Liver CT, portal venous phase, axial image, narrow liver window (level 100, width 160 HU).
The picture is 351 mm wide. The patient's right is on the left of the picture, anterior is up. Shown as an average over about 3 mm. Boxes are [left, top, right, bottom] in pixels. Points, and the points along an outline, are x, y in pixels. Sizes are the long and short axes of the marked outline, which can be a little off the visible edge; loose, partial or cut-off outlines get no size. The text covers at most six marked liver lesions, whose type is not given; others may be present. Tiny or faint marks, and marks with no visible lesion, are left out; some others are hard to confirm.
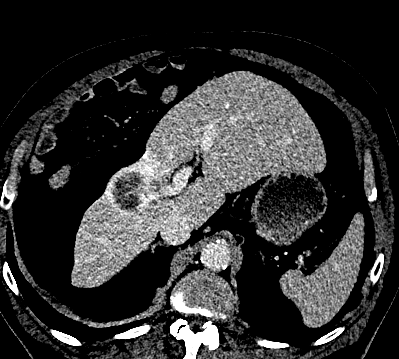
FINDINGS: A hypoattenuating mass is seen in the liver. It measures about 80 HU against about 125 HU in the liver around it. It shows heterogeneous contrast enhancement, from about 40 to 140 HU. Location on the image: (129, 187).
IMPRESSION: Hypoattenuating mass in the liver on this slice.